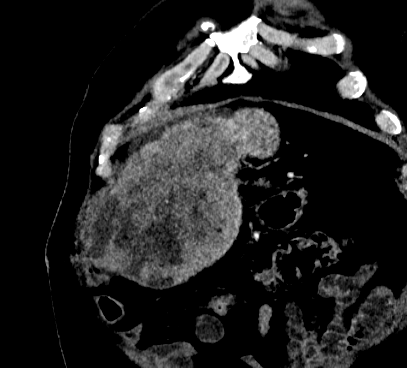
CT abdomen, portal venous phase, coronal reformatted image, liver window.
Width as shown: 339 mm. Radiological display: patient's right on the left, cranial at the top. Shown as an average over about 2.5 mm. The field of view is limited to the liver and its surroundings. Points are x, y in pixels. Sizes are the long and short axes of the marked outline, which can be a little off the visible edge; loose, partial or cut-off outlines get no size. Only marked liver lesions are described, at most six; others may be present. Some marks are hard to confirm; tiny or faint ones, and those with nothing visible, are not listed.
Findings: Large lesion in the liver, subcapsular. It enhances only in part, measuring from about 20 to 90 HU. Location on the image: (173, 213).
IMPRESSION: Large lesion in the liver on this plane.